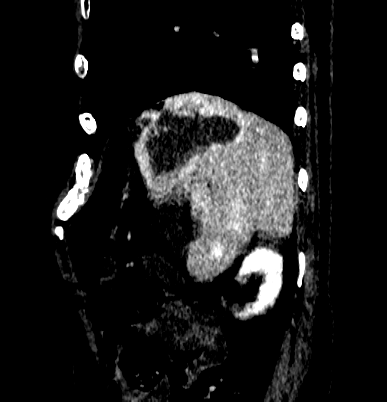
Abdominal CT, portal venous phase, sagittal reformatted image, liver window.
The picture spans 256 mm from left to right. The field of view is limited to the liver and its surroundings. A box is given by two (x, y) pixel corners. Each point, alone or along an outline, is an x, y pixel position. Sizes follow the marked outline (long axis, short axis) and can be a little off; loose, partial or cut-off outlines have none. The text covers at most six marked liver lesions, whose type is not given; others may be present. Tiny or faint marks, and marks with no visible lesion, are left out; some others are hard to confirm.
This plane shows a large lobulated hypoattenuating lesion in the right liver lobe, abutting the liver capsule. It measures about 45 HU against about 130 HU in the liver around it. It is partially enhancing. It could be a cluster of lesions or two adjacent lesions that have merged. Position: (183, 128).